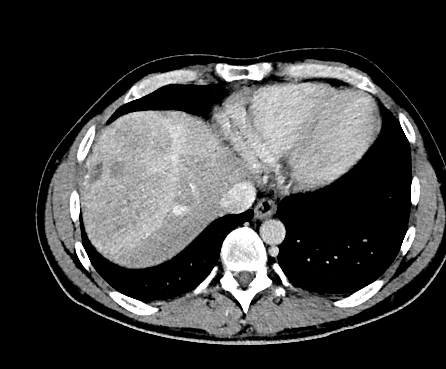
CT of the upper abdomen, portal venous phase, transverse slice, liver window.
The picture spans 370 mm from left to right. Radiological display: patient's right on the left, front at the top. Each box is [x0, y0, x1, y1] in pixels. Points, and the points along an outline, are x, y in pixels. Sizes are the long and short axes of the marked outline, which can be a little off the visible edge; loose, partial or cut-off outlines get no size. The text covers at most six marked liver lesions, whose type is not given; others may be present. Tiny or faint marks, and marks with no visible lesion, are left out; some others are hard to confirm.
An almost isoattenuating lesion is seen mostly in the right hepatic lobe; it measures about 112 x 74 mm on this slice. Location on the image: [86, 115, 178, 240].